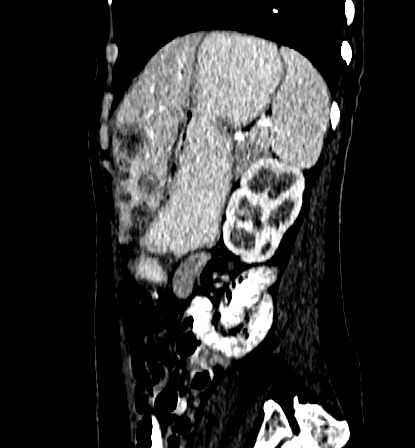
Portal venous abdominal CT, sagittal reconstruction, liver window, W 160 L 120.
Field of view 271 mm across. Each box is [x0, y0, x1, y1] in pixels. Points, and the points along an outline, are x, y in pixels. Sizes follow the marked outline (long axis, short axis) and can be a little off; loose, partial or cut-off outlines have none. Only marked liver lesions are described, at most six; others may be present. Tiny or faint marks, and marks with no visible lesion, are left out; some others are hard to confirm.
FINDINGS: There is a large hypoattenuating mass in the left liver lobe. Its attenuation is about 90 HU; the adjacent liver is about 140 HU. It enhances unevenly, from about 60 to 125 HU. Its outline is notched, as when neighboring lesions touch. Position: (128, 142).
IMPRESSION: Large hypoattenuating mass in the left liver lobe on this plane.